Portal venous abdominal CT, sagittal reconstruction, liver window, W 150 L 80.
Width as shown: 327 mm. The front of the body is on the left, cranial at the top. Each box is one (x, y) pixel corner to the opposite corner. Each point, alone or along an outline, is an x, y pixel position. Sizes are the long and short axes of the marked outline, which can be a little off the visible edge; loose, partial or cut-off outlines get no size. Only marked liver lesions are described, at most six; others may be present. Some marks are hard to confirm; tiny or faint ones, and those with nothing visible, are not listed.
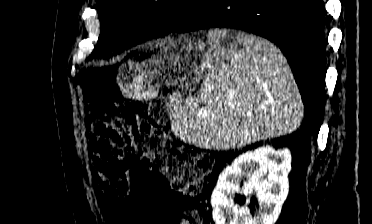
This plane shows two marked liver lesions. (1) Large hypoattenuating lesion, in the right lobe, abutting the liver capsule, at (177, 62). (2) Poorly enhancing, hypoattenuating lesion, 1.9 x 1.3 cm, in the right liver lobe, outline 229,31 232,31 234,33 235,42 241,44 240,49 234,49 231,45 224,45 223,41 226,38. Lesion 1's attenuation is about 45 HU; the adjacent liver is about 90 HU. It enhances only in part, measuring from about 15 to 80 HU.